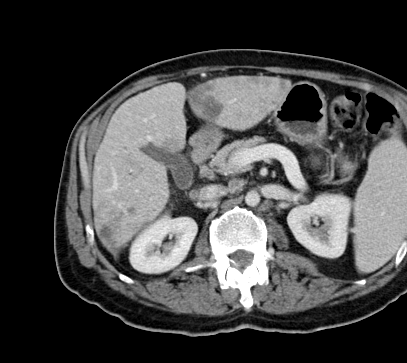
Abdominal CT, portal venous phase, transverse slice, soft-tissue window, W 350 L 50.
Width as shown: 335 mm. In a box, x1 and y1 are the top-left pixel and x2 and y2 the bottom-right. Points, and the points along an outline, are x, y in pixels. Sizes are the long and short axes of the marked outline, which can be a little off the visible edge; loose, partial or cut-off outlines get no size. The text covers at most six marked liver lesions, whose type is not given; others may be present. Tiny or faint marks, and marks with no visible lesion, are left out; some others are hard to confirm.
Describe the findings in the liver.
This slice shows four marked liver lesions. (1) 2.7 x 1.9 cm poorly enhancing, hypoattenuating focal lesion mostly in the left hepatic lobe, outline 207,87 208,93 221,105 221,110 219,114 213,119 204,116 194,102 197,93. (2) Poorly enhancing, hypoattenuating lesion in the right hepatic lobe, subcapsular, at (108, 233). This slice passes near its lower end. (3) 1.5 x 1.2 cm hypoattenuating focal lesion in the liver, outline 168,138 173,138 177,140 180,144 180,147 175,151 169,151 165,149 163,143. (4) Hypoattenuating focal lesion, 0.6 cm, in the right liver lobe, within x1=128 y1=207 x2=134 y2=213. At this size, lesion 4 is too small to characterize.
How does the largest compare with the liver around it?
Lesion 1 measures about 45 HU against about 110 HU in the liver around it.